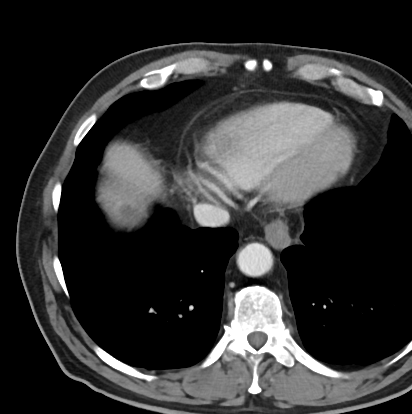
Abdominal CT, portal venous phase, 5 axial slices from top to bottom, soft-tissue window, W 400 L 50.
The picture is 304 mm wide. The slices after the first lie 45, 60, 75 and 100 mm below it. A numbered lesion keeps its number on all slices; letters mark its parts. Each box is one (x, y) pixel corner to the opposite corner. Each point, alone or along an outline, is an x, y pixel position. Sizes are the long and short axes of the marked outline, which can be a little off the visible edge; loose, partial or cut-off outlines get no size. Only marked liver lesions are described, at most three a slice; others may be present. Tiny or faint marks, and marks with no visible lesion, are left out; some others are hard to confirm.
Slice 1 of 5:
(1) A round hypoattenuating lesion is seen in the right liver lobe, subcapsular. This slice passes near its upper end. It measures about 25 HU against about 95 HU in the liver around it. It lies at (128, 215).
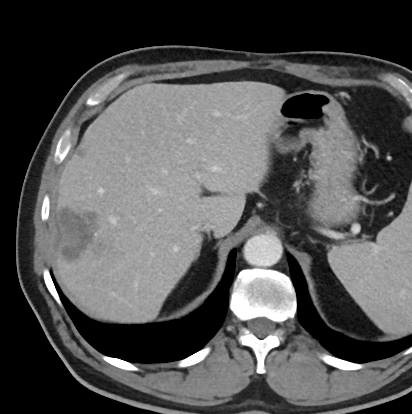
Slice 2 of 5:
Two focal liver lesions are marked on this slice. (2) 41 x 37 mm poorly enhancing, hypoattenuating mass in the right lobe, within (52, 207) to (95, 260). (3) 5 mm hypoattenuating lesion in the right liver lobe, anteriorly, within (78, 150) to (84, 155). Lesion 3 is too small to characterize. Lesion 2 is hypoattenuating to the liver parenchyma by about 55 HU (40 versus 95 HU).
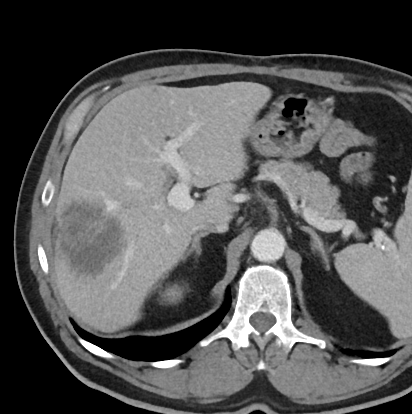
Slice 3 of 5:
(2) There is a rounded hypoattenuating, poorly enhancing lesion in the right hepatic lobe, measuring about 58 x 51 mm. It is hypoattenuating to the liver parenchyma by about 55 HU (40 versus 95 HU). Location on the image: (53, 200) to (124, 276).
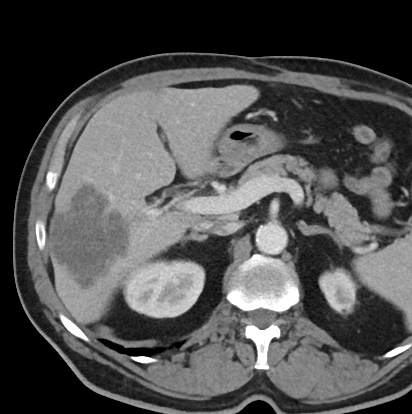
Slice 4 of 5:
(2) This slice shows a hypoattenuating, poorly enhancing lesion in the right lobe, about 78 x 59 mm. It is hypoattenuating to the liver parenchyma by about 65 HU (35 versus 100 HU). Its bounding box is (49, 184) to (129, 288).
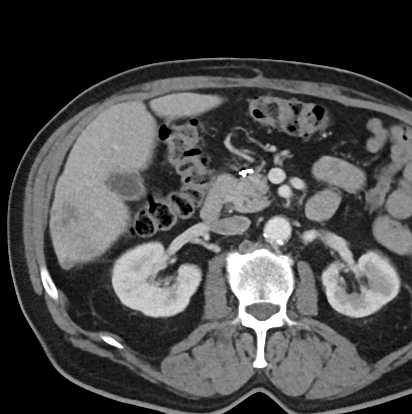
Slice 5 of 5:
(2) There is a hypoattenuating lesion in the right hepatic lobe. It is larger on the slices above. Its attenuation is about 60 HU; the adjacent liver is about 95 HU. It lies at (69, 214).
IMPRESSION: These slices show three marked liver lesions in the right lobe. The largest has a longest axial diameter of 78 mm over all slices, spans 80 mm from top to bottom and holds about 130 mL.